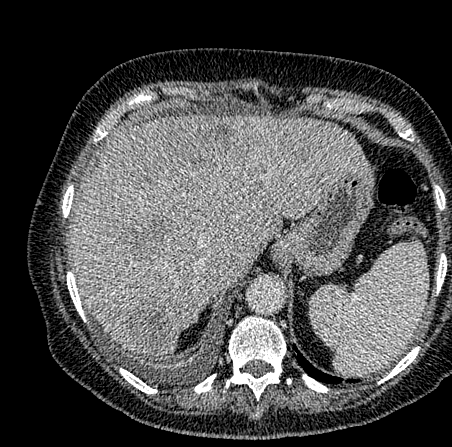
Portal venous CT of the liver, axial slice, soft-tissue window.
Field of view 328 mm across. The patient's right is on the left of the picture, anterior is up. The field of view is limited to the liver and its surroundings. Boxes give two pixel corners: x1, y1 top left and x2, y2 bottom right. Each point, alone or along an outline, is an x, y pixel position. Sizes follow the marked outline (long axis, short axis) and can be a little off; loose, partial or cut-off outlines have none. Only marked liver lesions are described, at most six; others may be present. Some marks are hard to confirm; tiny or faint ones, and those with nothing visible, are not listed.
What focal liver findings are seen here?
At least three marked liver lesions are seen on this slice. (1) Hypoattenuating lesion, mostly in the right hepatic lobe, at (142, 239). (2) Hypoattenuating mass, in the right hepatic lobe, posteriorly, at (147, 316). (3) Hypoattenuating, poorly enhancing lesion, in the left liver lobe, at (220, 132). It is larger on the slices above.
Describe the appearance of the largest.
Lesion 1 measures about 70 HU against about 90 HU in the liver around it.